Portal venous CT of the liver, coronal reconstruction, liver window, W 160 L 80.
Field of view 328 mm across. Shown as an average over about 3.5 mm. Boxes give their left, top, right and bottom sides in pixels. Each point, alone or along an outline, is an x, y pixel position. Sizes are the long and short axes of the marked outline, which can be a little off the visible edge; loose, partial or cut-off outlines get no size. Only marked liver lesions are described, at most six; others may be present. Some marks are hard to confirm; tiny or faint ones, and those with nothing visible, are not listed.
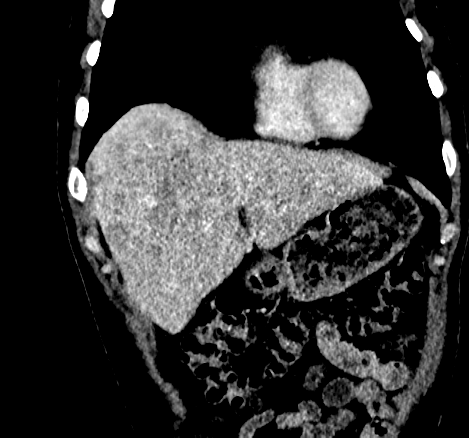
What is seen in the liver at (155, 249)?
Hypoattenuating focal lesion in the liver.
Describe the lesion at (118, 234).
Faintly hypoattenuating lesion in the liver. It measures about 90 HU against about 105 HU in the liver around it.
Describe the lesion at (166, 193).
Slightly hypoattenuating lesion in the liver. Its attenuation is about 85 HU; the adjacent liver is about 100 HU.